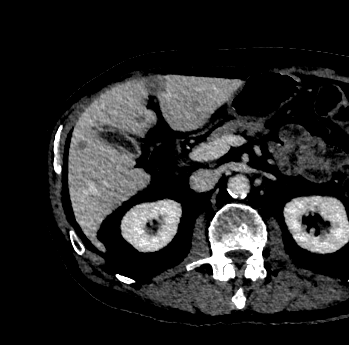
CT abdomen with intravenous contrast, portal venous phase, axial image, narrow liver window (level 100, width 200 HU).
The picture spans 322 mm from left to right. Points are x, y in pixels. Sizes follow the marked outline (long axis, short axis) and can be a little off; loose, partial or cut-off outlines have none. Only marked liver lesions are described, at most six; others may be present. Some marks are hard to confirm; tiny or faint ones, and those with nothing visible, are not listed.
{"findings": "At least three marked liver lesions are seen on this slice. (1) Hypoattenuating lesion, in the liver, at (155, 86). This slice passes near its lower end. (2) Hypoattenuating lesion, 0.8 cm, in the right lobe, at (81, 145). (3) Hypoattenuating lesion, 0.3 cm, in the right lobe, toward the front, at (141, 118). At this size, lesions 2 and 3 are too small to characterize.", "appearance": "Lesion 1's attenuation is about 65 HU; the adjacent liver is about 105 HU.", "impression": "Multiple liver lesions. All are hypoattenuating to the liver."}